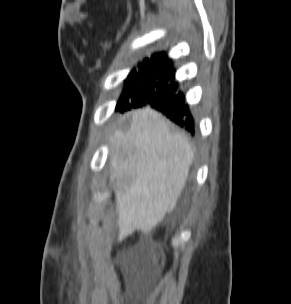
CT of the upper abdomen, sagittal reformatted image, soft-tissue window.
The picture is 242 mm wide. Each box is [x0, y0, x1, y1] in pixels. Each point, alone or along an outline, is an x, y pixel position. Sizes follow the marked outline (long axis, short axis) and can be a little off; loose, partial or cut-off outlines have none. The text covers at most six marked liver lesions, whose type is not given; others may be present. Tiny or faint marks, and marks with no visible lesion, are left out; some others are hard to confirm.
{"findings": "There are three marked areas on this plane; they are parts of two liver lesions. (1a) Hypoattenuating part, in the right lobe, at (123, 153). (1b) Hypoattenuating part, in the right liver lobe, at (126, 179). (2) Hypoattenuating lesion, 11 x 10 mm, in the right hepatic lobe, outline 119,118 128,118 129,120 128,127 125,127 124,129 118,127 117,123.", "appearance": "Part 1a measures about 75 HU against about 100 HU in the liver around it.", "impression": "Multiple liver lesions in the right lobe. All are hypoattenuating to the liver."}